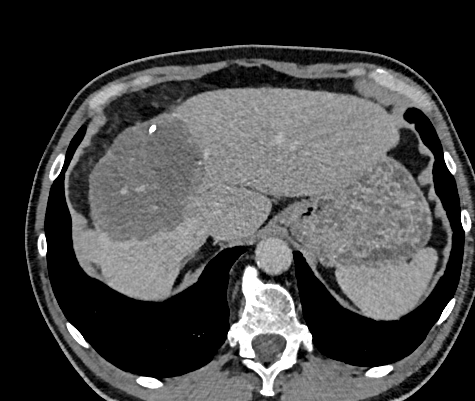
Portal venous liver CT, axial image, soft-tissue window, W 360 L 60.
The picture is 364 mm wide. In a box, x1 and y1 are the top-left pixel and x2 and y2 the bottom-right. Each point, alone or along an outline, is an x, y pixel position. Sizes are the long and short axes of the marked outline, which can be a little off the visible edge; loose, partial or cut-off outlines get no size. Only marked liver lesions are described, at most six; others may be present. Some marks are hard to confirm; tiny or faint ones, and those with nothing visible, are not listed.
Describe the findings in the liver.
There is an oval hypoattenuating lesion mainly in the right lobe, subcapsular, measuring about 10.6 x 7.7 cm.
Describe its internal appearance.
It is hypoattenuating to the liver parenchyma by about 50 HU (40 versus 90 HU). It contains markedly hyperattenuating material (over 500 HU) at (155, 126).
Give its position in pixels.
Location on the image: x1=90 y1=119 x2=203 y2=240.